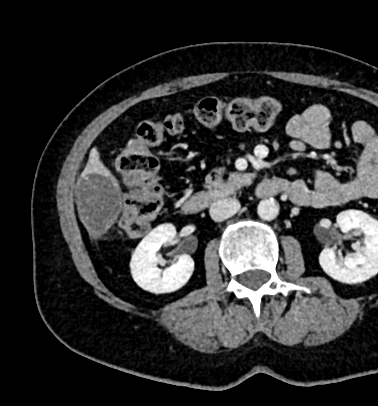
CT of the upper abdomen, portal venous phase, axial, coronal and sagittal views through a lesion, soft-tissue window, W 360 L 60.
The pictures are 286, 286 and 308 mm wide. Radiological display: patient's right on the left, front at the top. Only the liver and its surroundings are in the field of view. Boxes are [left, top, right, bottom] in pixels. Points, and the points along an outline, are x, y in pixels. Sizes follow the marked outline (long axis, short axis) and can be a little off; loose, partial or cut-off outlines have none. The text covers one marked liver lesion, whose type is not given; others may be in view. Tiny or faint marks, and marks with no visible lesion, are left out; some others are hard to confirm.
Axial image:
Oval lesion in the right liver lobe, abutting the liver capsule, about 41 x 32 mm. Its edge follows 91,176 100,177 107,180 121,201 120,210 115,222 111,226 106,228 98,228 90,224 81,211 78,203 78,188 82,181.
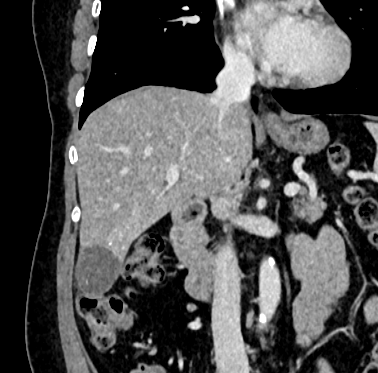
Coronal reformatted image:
40 x 32 mm. Outline: 91,245 98,245 99,247 110,249 110,252 113,253 114,256 117,256 118,263 121,264 121,267 116,268 117,273 110,287 93,296 84,295 79,291 76,284 76,272 83,249.
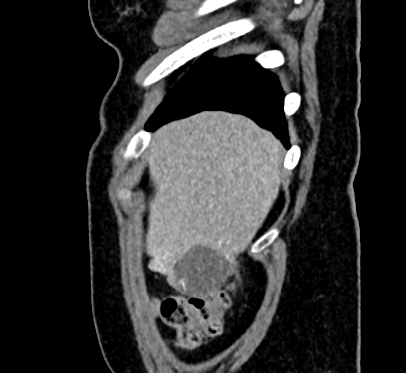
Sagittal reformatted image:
43 x 36 mm. Its edge follows 195,245 203,245 208,249 213,249 214,253 224,253 225,259 223,260 228,261 228,264 225,265 225,273 221,283 213,291 202,296 192,295 191,293 183,291 179,287 176,275 176,261 181,259 182,256 188,253.
Conclusion: The lesion has a longest axial diameter of 41 mm over all slices, spans 39 mm from top to bottom and holds about 25 mL.